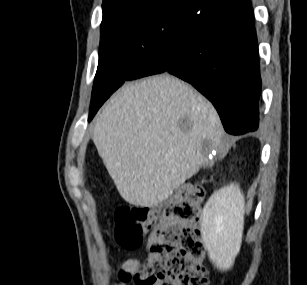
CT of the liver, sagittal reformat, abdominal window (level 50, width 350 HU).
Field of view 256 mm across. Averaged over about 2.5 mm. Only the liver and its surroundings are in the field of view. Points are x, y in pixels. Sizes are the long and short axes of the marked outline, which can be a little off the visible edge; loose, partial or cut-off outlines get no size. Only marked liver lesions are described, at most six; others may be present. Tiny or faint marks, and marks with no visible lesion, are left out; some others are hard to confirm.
FINDINGS: This plane shows two marked areas that join into one lesion outside it. (1a) Round hypoattenuating part, 1.6 x 1.3 cm, in the right hepatic lobe, at (185, 123). (1b) Hypoattenuating part, 1.5 x 1.1 cm, in the right lobe, toward the back, at (206, 146). Part 1a measures about 55 HU against about 95 HU in the liver around it.